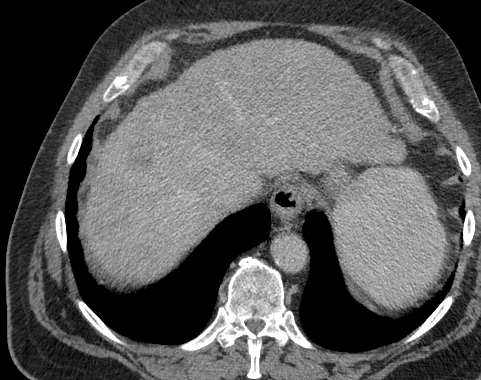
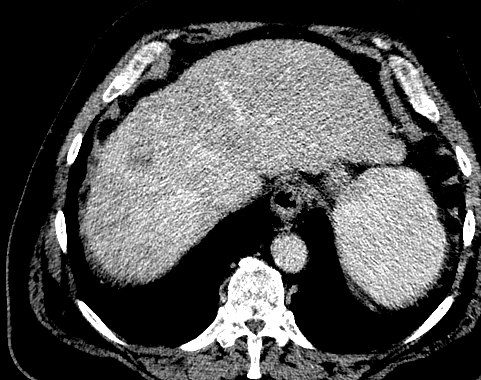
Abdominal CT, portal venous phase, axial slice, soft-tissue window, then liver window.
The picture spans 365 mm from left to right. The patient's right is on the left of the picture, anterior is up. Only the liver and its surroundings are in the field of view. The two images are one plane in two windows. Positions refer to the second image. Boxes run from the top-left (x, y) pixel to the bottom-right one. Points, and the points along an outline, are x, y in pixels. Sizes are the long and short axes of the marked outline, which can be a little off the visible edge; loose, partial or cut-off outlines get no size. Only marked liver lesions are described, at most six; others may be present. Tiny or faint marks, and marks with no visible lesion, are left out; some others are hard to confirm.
On this image: There is a hypoattenuating lesion mostly in the right hepatic lobe, measuring about 2.0 x 1.7 cm. It measures about 55 HU against about 80 HU in the liver around it. Position: (127, 148) to (151, 169).
IMPRESSION: Hypoattenuating lesion mostly in the right hepatic lobe, 2.0 cm on this slice.